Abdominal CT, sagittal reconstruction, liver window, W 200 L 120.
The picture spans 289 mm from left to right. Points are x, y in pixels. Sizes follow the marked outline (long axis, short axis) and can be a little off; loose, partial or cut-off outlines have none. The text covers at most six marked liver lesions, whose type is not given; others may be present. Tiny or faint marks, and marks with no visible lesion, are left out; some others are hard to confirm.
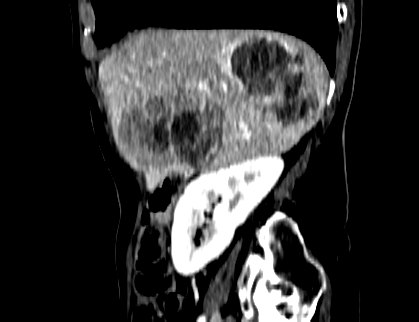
Findings: Two focal liver lesions are marked on this plane. (1) 74 by 52 mm ovoid hypoattenuating mass mainly in the right lobe, at (161, 133). (2) 72 by 44 mm hypoattenuating lesion in the right liver lobe, at (266, 70). Lesion 1's attenuation is about 90 HU; the adjacent liver is about 140 HU. Its attenuation is heterogeneous, from about 35 to 130 HU.
IMPRESSION: Two liver lesions in the right lobe, the largest 7.4 cm on this plane.